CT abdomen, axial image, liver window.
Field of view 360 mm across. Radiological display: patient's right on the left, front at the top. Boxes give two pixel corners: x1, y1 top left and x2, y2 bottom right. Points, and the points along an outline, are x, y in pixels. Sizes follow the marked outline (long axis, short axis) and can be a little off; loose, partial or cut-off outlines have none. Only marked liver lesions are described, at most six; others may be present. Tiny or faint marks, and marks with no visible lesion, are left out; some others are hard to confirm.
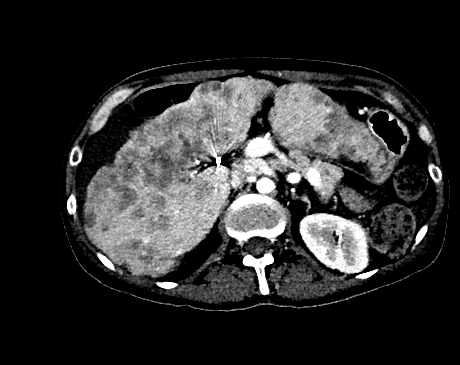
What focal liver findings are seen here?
This slice shows six marked liver lesions. (1) Large hypoattenuating mass, mainly in the right lobe, at (158, 158). (2) Hypoattenuating mass lesion, mostly in the left hepatic lobe, at (340, 132). It is larger on the slices above. (3) Hypoattenuating lesion, mainly in the left lobe, at (225, 91). (4) Hypoattenuating lesion in the left lobe, at (317, 97). This slice passes near its lower end. (5) Hypoattenuating lesion, in the right hepatic lobe, posteriorly, at (134, 245). (6) Hypoattenuating lesion in the right lobe, toward the back, at (145, 257).
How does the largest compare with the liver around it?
Lesion 1 is hypoattenuating to the liver parenchyma by about 30 HU (80 versus 110 HU). It may consist of adjoining lesions.